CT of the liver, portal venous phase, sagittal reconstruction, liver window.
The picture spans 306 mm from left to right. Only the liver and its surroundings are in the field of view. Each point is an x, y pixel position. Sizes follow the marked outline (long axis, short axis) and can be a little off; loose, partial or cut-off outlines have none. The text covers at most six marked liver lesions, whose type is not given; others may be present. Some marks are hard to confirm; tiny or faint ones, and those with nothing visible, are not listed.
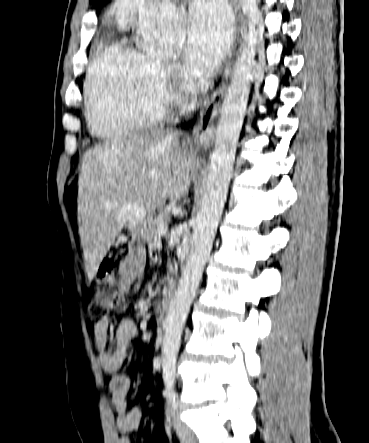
Hyperattenuating lesion in the left liver lobe. It measures about 105 HU against about 75 HU in the liver around it. Position: (134, 212).